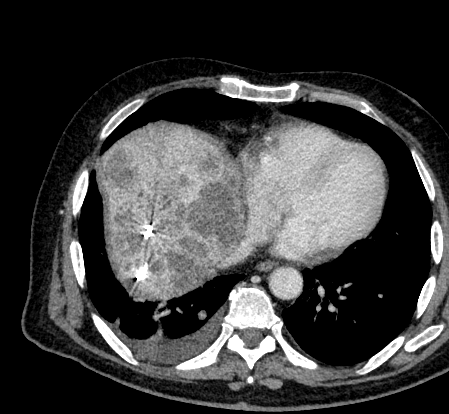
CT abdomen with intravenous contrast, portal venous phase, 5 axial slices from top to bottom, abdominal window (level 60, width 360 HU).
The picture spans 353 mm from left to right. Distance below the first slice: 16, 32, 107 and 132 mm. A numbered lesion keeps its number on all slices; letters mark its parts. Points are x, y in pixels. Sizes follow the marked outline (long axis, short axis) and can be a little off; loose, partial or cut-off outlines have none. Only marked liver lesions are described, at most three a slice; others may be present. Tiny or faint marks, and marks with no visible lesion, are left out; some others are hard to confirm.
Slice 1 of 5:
One marked liver lesion appears as four separate parts on this slice. (1a) Large heterogeneous part, in the liver, at (163, 239). (1b) 3.2 x 2.7 cm round hypoattenuating part in the right hepatic lobe, at (117, 170). (1c) Rounded hypoattenuating part, 1.9 x 1.7 cm, in the left hepatic lobe, at (211, 164). Part 1a is heterogeneous, ranging from about 35 to 150 HU. A markedly hyperattenuating focus of over 1000 HU lies within it.
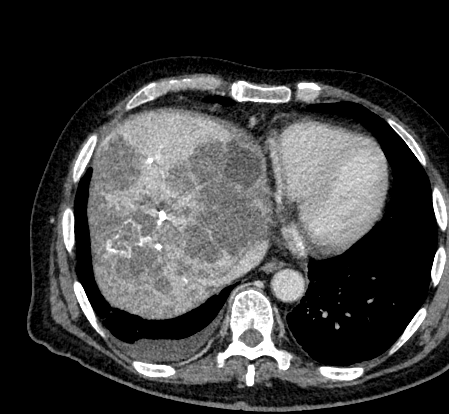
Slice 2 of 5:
(1) This slice shows a lobulated hypoattenuating lesion in the liver, about 15.7 x 13.7 cm overall. It is hypoattenuating to the liver parenchyma by about 45 HU (70 versus 115 HU). It is heterogeneous, ranging from about 30 to 130 HU.
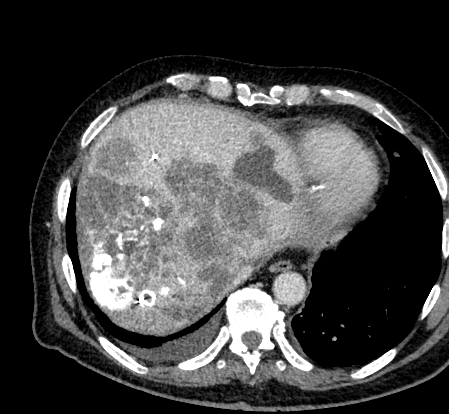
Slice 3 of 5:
(1) Lobulated heterogeneous lesion in the liver, subcapsular, about 18.9 x 14.2 cm overall. It may consist of adjoining lesions. It contains markedly hyperattenuating material (over 500 HU).
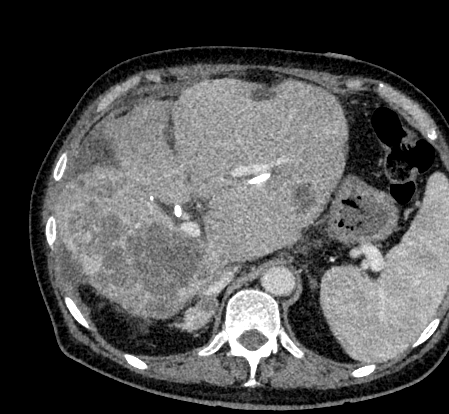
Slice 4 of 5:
This slice shows at least four marked liver lesions. (1) Large hypoattenuating lesion, mainly in the right lobe, at (146, 266). (2) Hypoattenuating, poorly enhancing lesion, 2.5 x 2.1 cm, in the left liver lobe, at (303, 197). (3) Hypoattenuating lesion, 2.0 x 1.3 cm, in the left lobe, subcapsular, at (260, 93). Lesion 1's attenuation is about 65 HU; the adjacent liver is about 95 HU. It enhances only in part, measuring from about 35 to 115 HU.
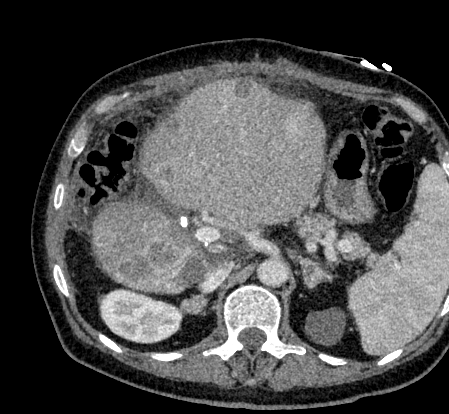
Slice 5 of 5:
This slice shows four marked liver lesions. (1) Large hypoattenuating mass mainly in the right lobe, subcapsular, at (135, 247). This slice passes near its lower end. (4) 1.5 x 1.4 cm rounded poorly enhancing, hypoattenuating focal lesion in the left liver lobe, at (242, 87). (5) Rounded hypoattenuating, poorly enhancing focal lesion, 1.2 x 1.1 cm, in the liver, at (173, 126). Lesion 1 is hypoattenuating to the liver parenchyma by about 20 HU (80 versus 100 HU). It shows heterogeneous contrast enhancement, from about 45 to 120 HU.
Summary: These slices show seven marked liver lesions in both lobes.